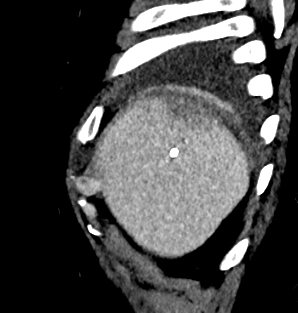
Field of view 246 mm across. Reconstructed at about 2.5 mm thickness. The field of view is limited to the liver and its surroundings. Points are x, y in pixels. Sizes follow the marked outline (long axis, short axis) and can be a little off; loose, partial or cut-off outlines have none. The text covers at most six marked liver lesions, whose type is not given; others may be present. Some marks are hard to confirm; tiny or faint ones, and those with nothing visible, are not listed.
CT of the liver, portal venous phase, sagittal reconstruction, liver window, W 180 L 80.
- Findings: Hypoattenuating lesion in the right lobe.
- Appearance: It is hypoattenuating to the liver parenchyma by about 30 HU (70 versus 100 HU).
- Position: (196, 110).
- Impression: Hypoattenuating lesion in the right lobe.